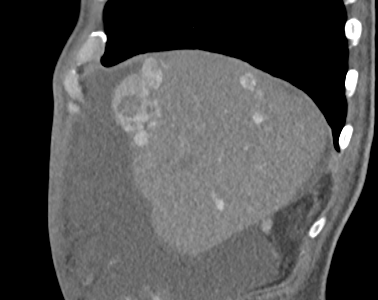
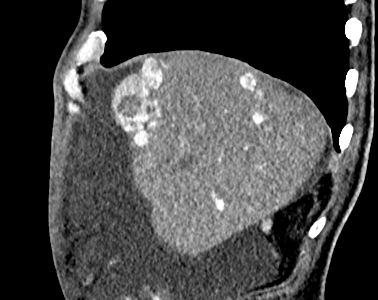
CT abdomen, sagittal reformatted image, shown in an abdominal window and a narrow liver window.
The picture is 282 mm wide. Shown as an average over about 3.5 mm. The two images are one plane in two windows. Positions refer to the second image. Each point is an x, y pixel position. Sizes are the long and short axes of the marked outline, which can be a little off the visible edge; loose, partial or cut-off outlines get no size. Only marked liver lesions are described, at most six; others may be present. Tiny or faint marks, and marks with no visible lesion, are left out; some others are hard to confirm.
Findings: Six marked liver lesions are seen on this plane. (1) Large lobulated hyperattenuating lesion, in the right liver lobe, at (140, 118). Only its margin lies in this plane. (2) Hyperattenuating focal lesion, 14 x 13 mm, in the right hepatic lobe, at (249, 81). (3) Hypoattenuating lesion, 13 x 10 mm, in the right hepatic lobe, at (186, 162). (4) 11 x 7 mm hyperattenuating lesion in the right hepatic lobe, toward the back, at (257, 118). (5) Hyperattenuating lesion, in the right lobe, at (218, 204). (6) 8 x 4 mm hyperattenuating lesion in the right hepatic lobe, posteriorly, at (260, 94). Lesion 1 is hyperattenuating to the liver parenchyma by about 25 HU (70 versus 45 HU). It is heterogeneous, ranging from about 35 to 110 HU. Its outline is notched, as when neighboring lesions touch.
Summary: Six liver lesions in the right lobe on this plane.